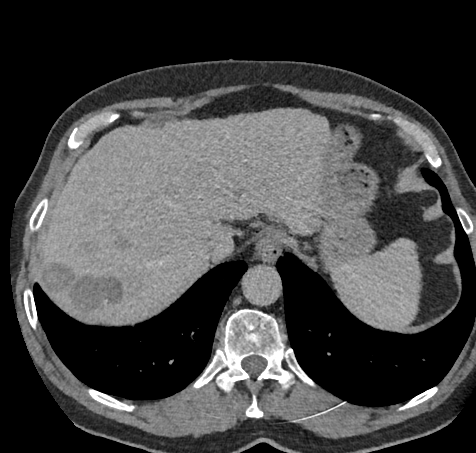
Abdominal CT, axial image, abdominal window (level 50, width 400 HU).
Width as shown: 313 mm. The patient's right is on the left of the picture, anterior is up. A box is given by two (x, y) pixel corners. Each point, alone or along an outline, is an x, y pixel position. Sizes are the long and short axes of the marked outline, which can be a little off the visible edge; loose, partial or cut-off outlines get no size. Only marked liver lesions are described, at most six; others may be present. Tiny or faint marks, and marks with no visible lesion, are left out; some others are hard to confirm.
Description: This slice shows at least two marked liver lesions. (1) Lobulated hypoattenuating lesion in the right hepatic lobe, toward the back, 56 x 24 mm overall, outline (51, 263) (61, 263) (67, 266) (76, 278) (85, 276) (113, 277) (122, 284) (122, 297) (118, 301) (106, 304) (101, 308) (90, 311) (81, 311) (72, 304) (66, 291) (51, 292) (43, 284) (41, 279) (42, 271). (2) Hypoattenuating lesion, in the right lobe, at (121, 242). It is larger on the slices below. Lesion 1 measures about 50 HU against about 85 HU in the liver around it. It may consist of adjoining lesions.
Impression: Multiple liver lesions in the right lobe, up to 5.6 cm here.